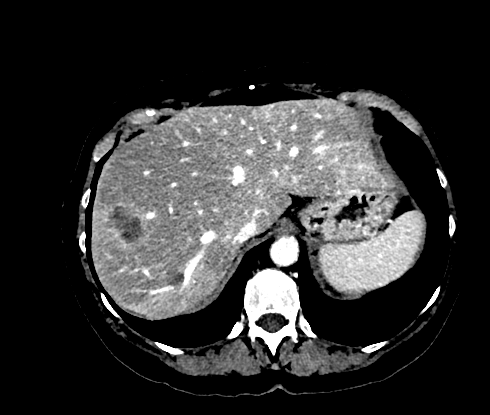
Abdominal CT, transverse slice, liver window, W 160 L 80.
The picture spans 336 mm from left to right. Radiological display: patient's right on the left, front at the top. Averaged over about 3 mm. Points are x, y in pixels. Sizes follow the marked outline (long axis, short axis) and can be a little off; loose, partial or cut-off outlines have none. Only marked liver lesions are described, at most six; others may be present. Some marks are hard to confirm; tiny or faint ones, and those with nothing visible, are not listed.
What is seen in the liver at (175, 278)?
Round hypoattenuating lesion in the right lobe, toward the back. It is larger on the slices below. It is hypoattenuating to the liver parenchyma by about 40 HU (60 versus 100 HU).
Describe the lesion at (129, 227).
Oval hypoattenuating lesion in the right liver lobe, about 26 by 17 mm. It is hypoattenuating to the liver parenchyma by about 35 HU (55 versus 90 HU).